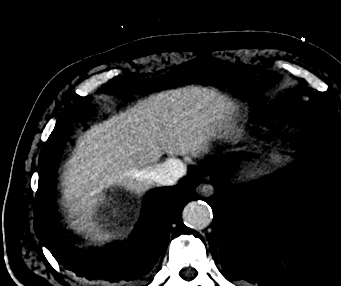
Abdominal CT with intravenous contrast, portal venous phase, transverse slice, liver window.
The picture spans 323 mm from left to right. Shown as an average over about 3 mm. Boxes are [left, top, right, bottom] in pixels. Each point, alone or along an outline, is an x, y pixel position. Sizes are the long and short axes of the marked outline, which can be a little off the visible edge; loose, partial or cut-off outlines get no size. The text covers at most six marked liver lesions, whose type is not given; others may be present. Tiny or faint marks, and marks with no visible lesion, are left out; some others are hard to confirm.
There is a round hypoattenuating mass lesion in the right hepatic lobe, posteriorly, subcapsular, measuring about 5.1 x 4.8 cm. It measures about 30 HU against about 90 HU in the liver around it. Its bounding box is [92, 186, 140, 236].